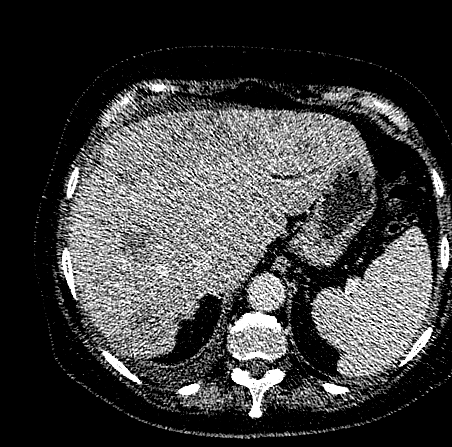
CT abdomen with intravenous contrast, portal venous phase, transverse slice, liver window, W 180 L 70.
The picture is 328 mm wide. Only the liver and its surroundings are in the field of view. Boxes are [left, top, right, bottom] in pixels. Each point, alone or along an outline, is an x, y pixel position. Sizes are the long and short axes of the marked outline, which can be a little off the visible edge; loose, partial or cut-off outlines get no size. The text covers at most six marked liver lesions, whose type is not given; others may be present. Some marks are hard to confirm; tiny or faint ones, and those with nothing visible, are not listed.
Description: At least four marked liver lesions are seen on this slice. (1) Rounded hypoattenuating lesion, 27 x 25 mm, in the right lobe, outline 143,225 150,228 153,232 153,241 146,257 136,259 128,255 121,249 121,232 125,229 134,229. (2) Hypoattenuating lesion in the right hepatic lobe, posteriorly, at (145, 319). (3) Rounded hypoattenuating focal lesion in the right lobe, at (125, 177). This slice passes near its upper end. (4) Hypoattenuating lesion in the left hepatic lobe, at (221, 130). It is larger on the slices above. Lesion 1's attenuation is about 65 HU; the adjacent liver is about 90 HU.
IMPRESSION: Multiple liver lesions in both lobes. All are hypoattenuating to the liver.